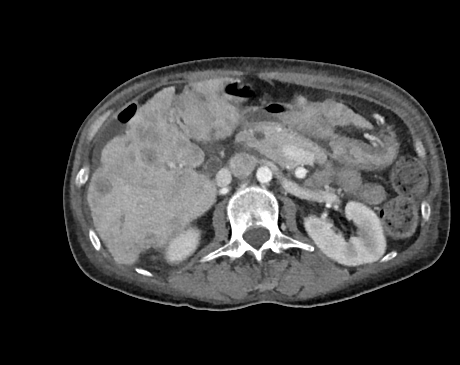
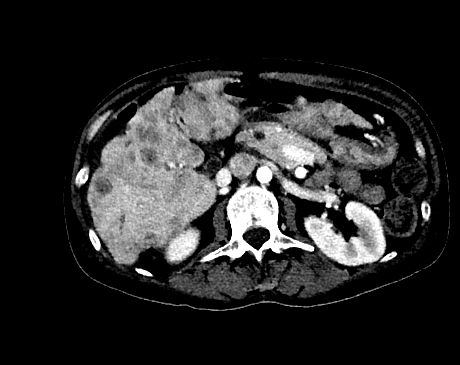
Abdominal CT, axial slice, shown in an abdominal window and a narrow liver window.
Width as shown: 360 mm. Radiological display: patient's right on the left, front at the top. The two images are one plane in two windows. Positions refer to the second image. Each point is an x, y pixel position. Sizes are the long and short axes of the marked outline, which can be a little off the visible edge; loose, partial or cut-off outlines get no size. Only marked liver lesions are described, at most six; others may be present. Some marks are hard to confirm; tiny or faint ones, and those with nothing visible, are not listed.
There are at least six marked areas on this slice; they are parts of at least three liver lesions. (1a) Hypoattenuating part, in the right hepatic lobe, at (152, 145). It is larger on the slices above. (1b) Slightly hypoattenuating part in the right hepatic lobe, at (123, 161). It is larger on the slices above. (1c) Hypoattenuating part in the right hepatic lobe, at (182, 178). This slice passes near its lower end. (1d) Hypoattenuating part, in the right hepatic lobe, at (102, 185). It is larger on the slices above. (2) Mildly hypoattenuating focal lesion, in the left hepatic lobe, at (326, 119). This slice passes near its lower end. (3) Hypoattenuating lesion in the right hepatic lobe, posteriorly, at (150, 236). This slice passes near its upper end. Part 1a is hypoattenuating to the liver parenchyma by about 20 HU (80 versus 100 HU).